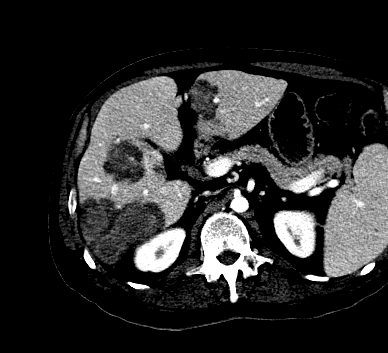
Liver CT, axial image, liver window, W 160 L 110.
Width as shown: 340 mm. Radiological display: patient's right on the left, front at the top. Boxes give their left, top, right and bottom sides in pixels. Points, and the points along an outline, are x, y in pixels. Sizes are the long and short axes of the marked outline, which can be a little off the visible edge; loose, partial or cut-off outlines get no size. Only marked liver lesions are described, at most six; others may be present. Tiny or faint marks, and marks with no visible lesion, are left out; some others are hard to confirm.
Description: One marked liver lesion appears as at least three separate parts on this slice. (1a) 75 by 50 mm hypoattenuating part in the right hepatic lobe, outline (104, 198) (111, 200) (117, 207) (121, 207) (135, 201) (141, 203) (154, 203) (163, 213) (164, 224) (152, 235) (130, 243) (117, 256) (101, 255) (90, 245) (82, 232) (80, 224) (80, 211) (83, 202) (86, 200) (99, 200). (1b) Rounded hypoattenuating part, 40 by 38 mm, in the right liver lobe, outline (123, 140) (130, 141) (140, 148) (142, 151) (141, 163) (144, 169) (144, 172) (143, 175) (137, 181) (134, 182) (115, 181) (113, 177) (107, 173) (103, 168) (103, 164) (107, 159) (110, 146) (113, 143). (1c) 37 by 26 mm oval hypoattenuating part in the left liver lobe, subcapsular, outline (198, 79) (204, 79) (212, 85) (217, 87) (217, 93) (214, 99) (216, 104) (215, 115) (211, 119) (203, 119) (192, 106) (191, 103) (190, 90) (193, 84). Part 1a's attenuation is about 65 HU; the adjacent liver is about 125 HU.